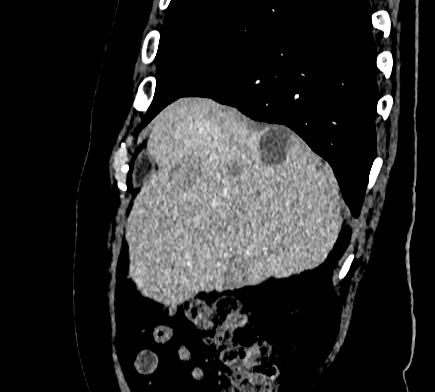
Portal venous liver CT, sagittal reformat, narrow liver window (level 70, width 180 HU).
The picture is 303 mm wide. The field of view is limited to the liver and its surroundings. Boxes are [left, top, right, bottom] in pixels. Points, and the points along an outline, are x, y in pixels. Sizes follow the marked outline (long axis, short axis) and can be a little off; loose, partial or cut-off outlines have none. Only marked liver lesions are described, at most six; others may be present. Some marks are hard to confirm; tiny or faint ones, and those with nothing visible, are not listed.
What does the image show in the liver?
This plane shows four marked liver lesions. (1) Poorly enhancing, hypoattenuating lesion, 28 x 21 mm, in the right liver lobe, within [260, 128, 289, 165]. (2) 27 x 20 mm oval mildly hypoattenuating lesion in the right lobe, within [168, 155, 203, 190]. (3) 22 x 18 mm faintly hypoattenuating lesion in the right hepatic lobe, within [224, 255, 249, 286]. (4) Rounded hypoattenuating lesion, 12 x 10 mm, in the right liver lobe, within [228, 159, 243, 175].
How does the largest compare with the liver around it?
Lesion 1's attenuation is about 45 HU; the adjacent liver is about 90 HU.